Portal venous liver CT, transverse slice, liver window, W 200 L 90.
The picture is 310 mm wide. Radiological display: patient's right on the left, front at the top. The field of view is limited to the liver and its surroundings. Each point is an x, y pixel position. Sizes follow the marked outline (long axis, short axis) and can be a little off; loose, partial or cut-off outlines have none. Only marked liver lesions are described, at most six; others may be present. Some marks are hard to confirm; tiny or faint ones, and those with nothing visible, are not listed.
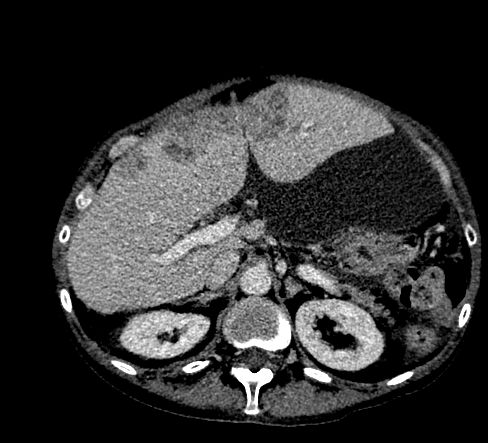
On this image: Two marked liver lesions are seen on this slice. (1) Large hypoattenuating mass lesion, mainly in the left lobe, at (188, 131). (2) 19 x 14 mm hypoattenuating lesion in the liver, at (130, 165). Lesion 1 measures about 80 HU against about 105 HU in the liver around it. Its outline is notched, as when neighboring lesions touch.
Impression: Two liver lesions on this slice.